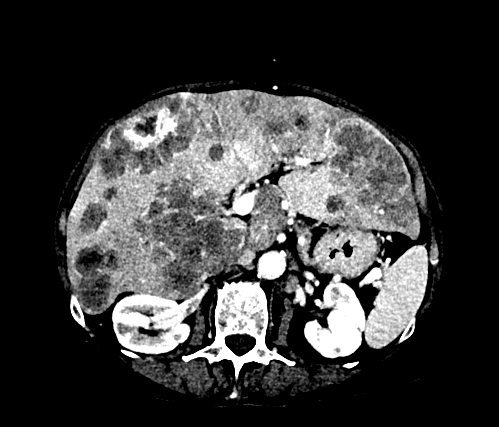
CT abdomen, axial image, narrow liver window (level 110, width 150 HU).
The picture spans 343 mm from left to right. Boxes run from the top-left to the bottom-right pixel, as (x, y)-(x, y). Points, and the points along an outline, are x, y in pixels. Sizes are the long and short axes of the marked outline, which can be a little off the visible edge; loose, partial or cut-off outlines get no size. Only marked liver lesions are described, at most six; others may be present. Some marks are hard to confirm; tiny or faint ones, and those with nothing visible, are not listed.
There are 11 marked areas on this slice; they are parts of five liver lesions. (1a) Lobulated hypoattenuating part in the liver, 81 x 66 mm overall, outline (177, 179) (191, 182) (196, 193) (215, 195) (223, 225) (241, 235) (234, 255) (223, 261) (220, 258) (215, 268) (205, 271) (197, 290) (188, 295) (166, 291) (164, 264) (155, 259) (153, 246) (133, 225) (158, 198) (158, 186) (169, 185). (1b) 82 x 45 mm hypoattenuating part in the left lobe, outline (353, 125) (369, 126) (375, 129) (402, 159) (407, 174) (407, 182) (404, 188) (413, 202) (415, 212) (414, 219) (408, 226) (397, 227) (383, 223) (375, 209) (357, 204) (350, 192) (349, 186) (340, 183) (335, 178) (330, 162) (336, 151) (335, 134) (340, 128). (1c) Heterogeneous part, 80 x 40 mm, in the liver, outline (173, 96) (181, 96) (191, 100) (195, 104) (198, 113) (198, 124) (188, 144) (183, 149) (174, 152) (167, 161) (149, 172) (127, 168) (121, 174) (114, 177) (109, 178) (104, 175) (99, 165) (99, 158) (101, 152) (108, 146) (111, 131) (145, 107) (150, 107) (161, 99). (2) Hypoattenuating mass lesion, 44 x 30 mm, in the right liver lobe, posteriorly, outline (91, 247) (98, 247) (103, 251) (112, 251) (118, 260) (117, 266) (107, 272) (110, 281) (108, 301) (103, 307) (97, 310) (91, 310) (83, 307) (79, 303) (75, 293) (75, 288) (80, 278) (80, 273) (76, 267) (76, 259) (81, 250). (3) 22 x 15 mm hypoattenuating focal lesion in the right liver lobe, outline (90, 204) (101, 205) (106, 212) (106, 216) (96, 229) (83, 231) (80, 228) (80, 219). (1d) Hypoattenuating part, in the left liver lobe, at (274, 128). Part 1a's attenuation is about 90 HU; the adjacent liver is about 135 HU. It is heterogeneous, ranging from about 65 to 125 HU. It may consist of adjoining lesions.